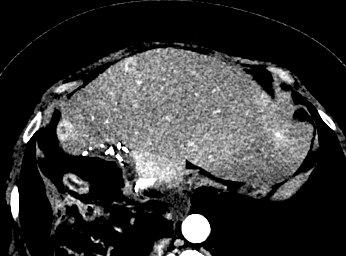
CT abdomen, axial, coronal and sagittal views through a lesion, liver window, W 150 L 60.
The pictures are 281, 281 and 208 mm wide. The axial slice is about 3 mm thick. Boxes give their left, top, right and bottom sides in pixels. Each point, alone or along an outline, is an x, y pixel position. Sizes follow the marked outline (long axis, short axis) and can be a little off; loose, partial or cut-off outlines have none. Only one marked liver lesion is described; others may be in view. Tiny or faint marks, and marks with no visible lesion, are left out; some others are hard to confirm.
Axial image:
Rounded hyperattenuating lesion in the liver, about 17 by 15 mm. Its attenuation is about 95 HU; the adjacent liver is about 65 HU. Its outline runs through (60, 121) (66, 121) (71, 123) (72, 136) (69, 139) (61, 139) (56, 136) (56, 126).
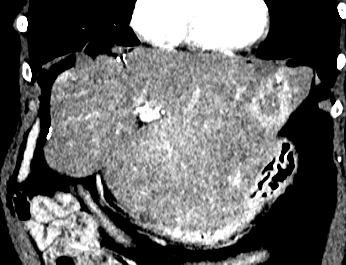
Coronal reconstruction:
13 by 8 mm. Outline: (66, 70) (70, 70) (72, 76) (69, 79) (59, 80) (58, 76) (60, 75) (60, 73) (64, 73).
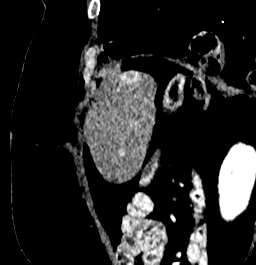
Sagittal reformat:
15 by 9 mm. Its outline runs through (128, 70) (135, 70) (139, 74) (139, 79) (123, 80) (122, 75).
IMPRESSION: The lesion has a longest axial diameter of 17 mm over all slices, spans 9 mm from top to bottom and holds about 1.2 mL.